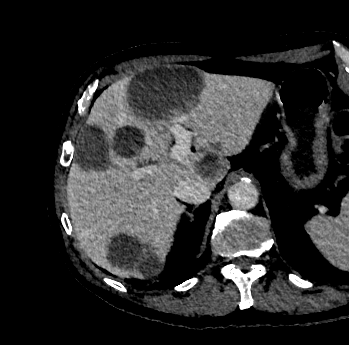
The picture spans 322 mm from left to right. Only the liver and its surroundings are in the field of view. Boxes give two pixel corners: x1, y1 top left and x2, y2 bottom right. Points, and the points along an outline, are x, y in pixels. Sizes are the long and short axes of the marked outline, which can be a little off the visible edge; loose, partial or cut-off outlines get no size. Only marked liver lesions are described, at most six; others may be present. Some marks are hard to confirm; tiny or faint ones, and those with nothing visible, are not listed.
Liver CT, portal venous phase, axial slice, liver window.
Four focal liver lesions are marked on this slice. (1) Hypoattenuating, poorly enhancing lesion, 7.3 x 5.3 cm, in the liver, outline 157,63 164,63 171,66 191,67 201,74 203,80 203,88 199,95 199,100 197,104 188,112 177,114 168,120 151,120 135,114 131,109 127,99 127,87 131,78 138,72. (2) Hypoattenuating, poorly enhancing lesion, 6.8 x 4.5 cm overall, in the right lobe, outline 86,125 97,125 101,127 110,139 113,137 115,131 118,128 124,126 132,126 141,131 144,144 141,150 132,156 126,157 112,152 110,154 110,164 105,169 85,170 75,162 74,141 77,133. (3) 5.4 x 3.3 cm hypoattenuating, poorly enhancing mass lesion in the right lobe, toward the back, outline 118,234 127,234 148,243 154,249 155,253 161,262 161,267 159,271 151,276 141,276 135,271 122,269 113,266 107,258 108,243 114,236. (4) Hypoattenuating, poorly enhancing lesion, 3.7 x 2.8 cm overall, in the liver, outline 214,141 218,141 221,144 220,150 216,153 224,162 225,169 219,177 209,179 204,178 198,174 195,168 195,163 196,161 206,154 213,152 210,147 210,143. Lesion 1's attenuation is about 45 HU; the adjacent liver is about 105 HU.